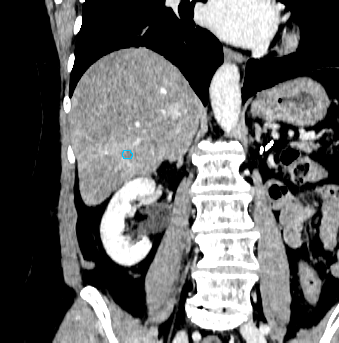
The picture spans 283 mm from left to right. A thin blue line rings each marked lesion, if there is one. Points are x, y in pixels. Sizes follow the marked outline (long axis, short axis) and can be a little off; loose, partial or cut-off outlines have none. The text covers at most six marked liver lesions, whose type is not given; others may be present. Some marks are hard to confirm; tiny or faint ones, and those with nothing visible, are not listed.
Liver CT, coronal reconstruction, liver window, W 200 L 40.
Description: There is a hypoattenuating lesion in the right hepatic lobe, measuring about 8 x 6 mm. At this size it is too small to characterize.
Conclusion: Hypoattenuating lesion in the right hepatic lobe, up to 8 mm here.